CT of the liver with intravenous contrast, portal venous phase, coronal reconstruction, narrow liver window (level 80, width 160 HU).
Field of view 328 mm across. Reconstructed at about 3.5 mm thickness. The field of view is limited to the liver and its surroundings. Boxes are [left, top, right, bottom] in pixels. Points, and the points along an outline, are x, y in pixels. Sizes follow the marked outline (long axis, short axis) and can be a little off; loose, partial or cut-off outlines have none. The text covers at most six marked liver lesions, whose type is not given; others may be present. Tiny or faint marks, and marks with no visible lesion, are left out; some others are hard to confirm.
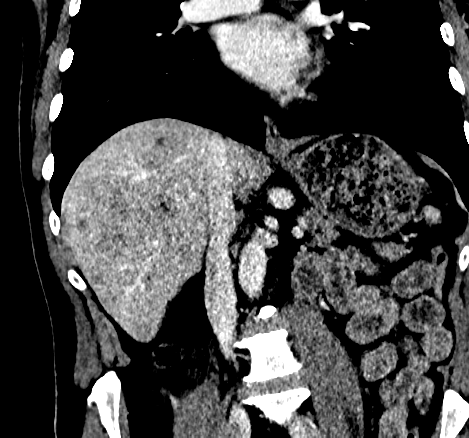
This plane shows at least four marked areas, which belong to at least three liver lesions. (1a) Large lobulated part with heterogeneous enhancement in the right liver lobe, at (120, 212). (2) Lobulated slightly hypoattenuating mass, mainly in the right lobe, at (168, 142). (1b) 8 mm hypoattenuating part in the right liver lobe, outline 82,219 89,223 86,228 81,228 78,225 79,220. (3) Hypoattenuating lesion in the right liver lobe, at (95, 278). Part 1a could be a cluster of lesions or two adjacent lesions that have merged.